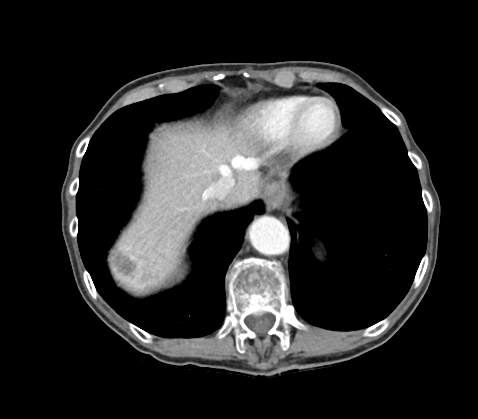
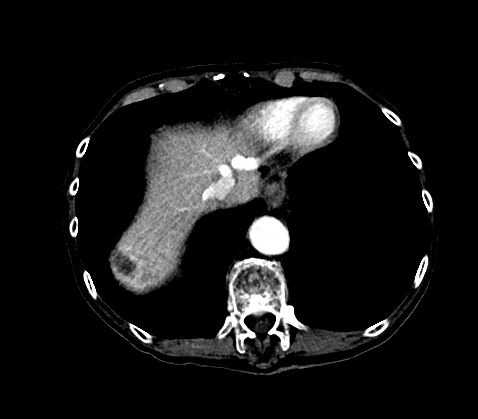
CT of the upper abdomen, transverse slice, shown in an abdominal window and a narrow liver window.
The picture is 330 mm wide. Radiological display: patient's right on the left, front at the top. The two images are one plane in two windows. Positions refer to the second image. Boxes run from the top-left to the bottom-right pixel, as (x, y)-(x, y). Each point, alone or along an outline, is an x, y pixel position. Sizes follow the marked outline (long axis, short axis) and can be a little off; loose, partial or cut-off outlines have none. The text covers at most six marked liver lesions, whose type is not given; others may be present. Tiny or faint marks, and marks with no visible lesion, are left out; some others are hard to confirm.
Findings: Oval hypoattenuating lesion in the right lobe, posteriorly. This slice passes near its upper end. Its attenuation is about 75 HU; the adjacent liver is about 135 HU. It lies at (125, 265).
IMPRESSION: Oval hypoattenuating lesion in the right lobe on this slice.